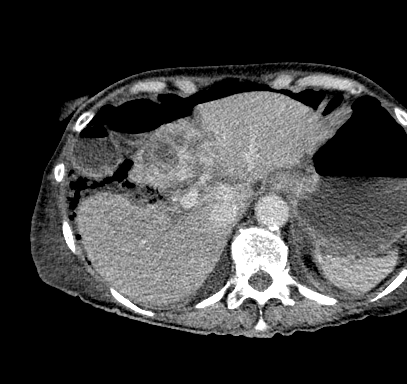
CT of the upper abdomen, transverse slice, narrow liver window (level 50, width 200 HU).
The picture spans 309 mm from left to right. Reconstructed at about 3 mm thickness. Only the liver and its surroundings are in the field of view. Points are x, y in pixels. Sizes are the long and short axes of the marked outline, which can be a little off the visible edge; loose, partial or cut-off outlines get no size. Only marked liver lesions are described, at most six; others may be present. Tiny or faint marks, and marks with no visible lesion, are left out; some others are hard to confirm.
On this image: Two marked liver lesions are seen on this slice. (1) Hypoattenuating lesion mostly in the right hepatic lobe, at (163, 151). (2) Hypoattenuating lesion in the liver, at (195, 123). Lesion 1 is hypoattenuating to the liver parenchyma by about 25 HU (45 versus 70 HU).
Conclusion: Two liver lesions on this slice.